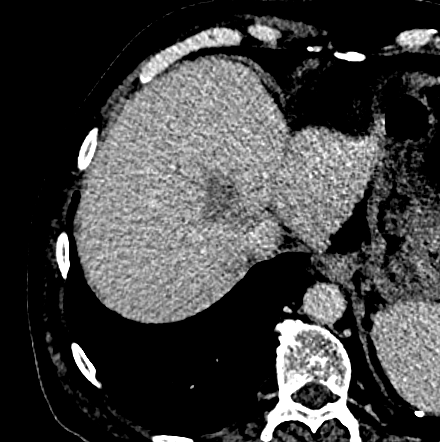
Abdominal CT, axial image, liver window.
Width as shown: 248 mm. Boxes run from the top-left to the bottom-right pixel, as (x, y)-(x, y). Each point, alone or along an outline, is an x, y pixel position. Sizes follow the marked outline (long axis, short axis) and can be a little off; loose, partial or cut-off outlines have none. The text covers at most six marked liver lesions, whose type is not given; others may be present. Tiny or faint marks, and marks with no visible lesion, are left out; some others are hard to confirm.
This slice shows a hypoattenuating mass lesion in the liver. This slice passes near its upper end. It is hypoattenuating to the liver parenchyma by about 30 HU (65 versus 95 HU). Location on the image: (221, 199).